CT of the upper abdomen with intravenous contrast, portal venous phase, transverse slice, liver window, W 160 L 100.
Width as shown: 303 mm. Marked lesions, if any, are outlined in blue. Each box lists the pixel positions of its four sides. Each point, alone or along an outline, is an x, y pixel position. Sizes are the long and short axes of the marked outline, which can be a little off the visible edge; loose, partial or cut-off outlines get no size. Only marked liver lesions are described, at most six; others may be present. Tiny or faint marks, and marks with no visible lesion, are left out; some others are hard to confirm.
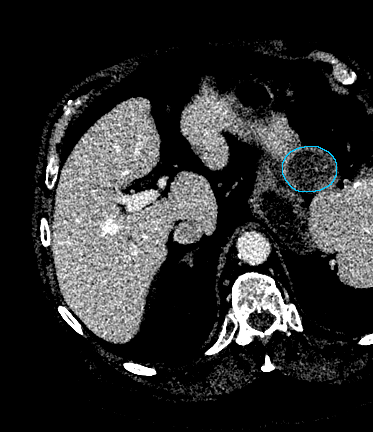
A poorly enhancing, hypoattenuating lesion is seen in the left hepatic lobe, subcapsular; it measures about 44 by 36 mm on this slice. It is hypoattenuating to the liver parenchyma by about 70 HU (50 versus 120 HU).